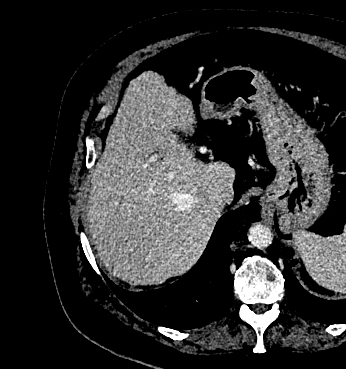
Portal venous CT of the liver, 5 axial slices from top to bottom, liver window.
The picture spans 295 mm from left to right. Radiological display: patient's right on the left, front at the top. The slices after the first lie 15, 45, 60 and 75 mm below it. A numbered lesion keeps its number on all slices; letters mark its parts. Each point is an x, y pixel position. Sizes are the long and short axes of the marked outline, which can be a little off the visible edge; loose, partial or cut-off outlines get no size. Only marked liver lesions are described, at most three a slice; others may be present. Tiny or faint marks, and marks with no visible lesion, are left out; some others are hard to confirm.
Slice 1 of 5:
No liver lesion is outlined on this slice. Liver attenuation is about 95 HU.
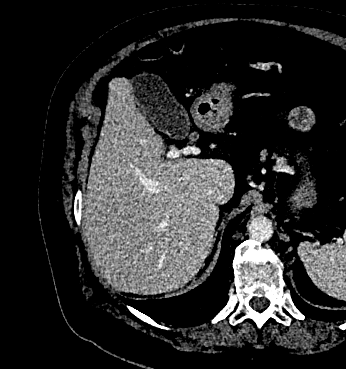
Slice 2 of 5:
No focal liver lesion is marked on this slice. The liver measures about 90 HU.
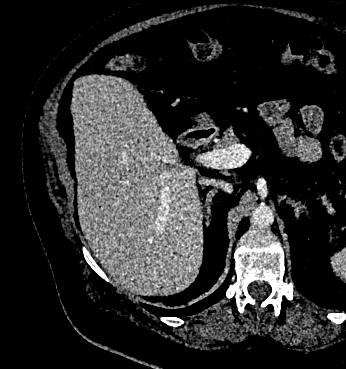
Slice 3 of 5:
No liver lesion is outlined on this slice. The liver measures about 90 HU.
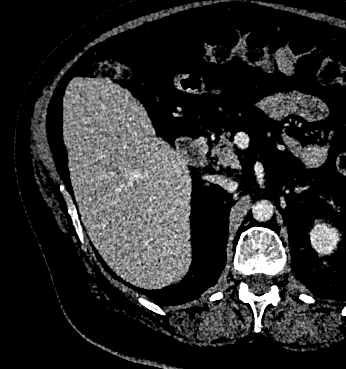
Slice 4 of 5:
No focal liver lesion is marked on this slice. The liver measures about 90 HU.
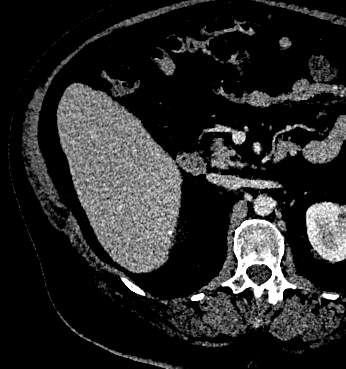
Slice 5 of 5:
No marked lesion here. The liver measures about 85 HU.
Conclusion: No focal liver lesion is marked in this scan.